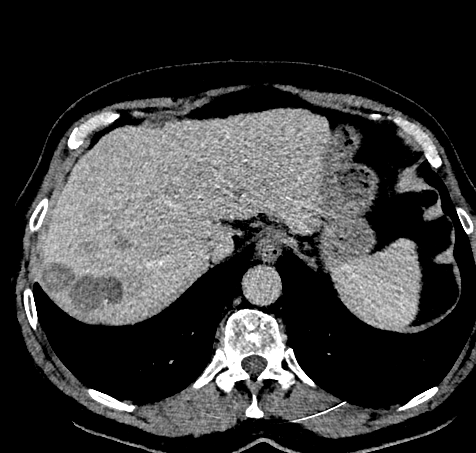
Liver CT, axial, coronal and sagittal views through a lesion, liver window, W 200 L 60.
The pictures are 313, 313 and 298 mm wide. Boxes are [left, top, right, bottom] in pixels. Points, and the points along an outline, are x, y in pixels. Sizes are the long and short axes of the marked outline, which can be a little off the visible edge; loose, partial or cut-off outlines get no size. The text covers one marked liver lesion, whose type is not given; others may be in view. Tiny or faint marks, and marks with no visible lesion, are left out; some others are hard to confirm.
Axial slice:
This slice shows a lobulated hypoattenuating mass lesion in the right lobe, posteriorly, about 56 x 24 mm overall. It measures about 50 HU against about 85 HU in the liver around it. It could be a cluster of lesions or two adjacent lesions that have merged. It lies within [41, 263, 123, 311].
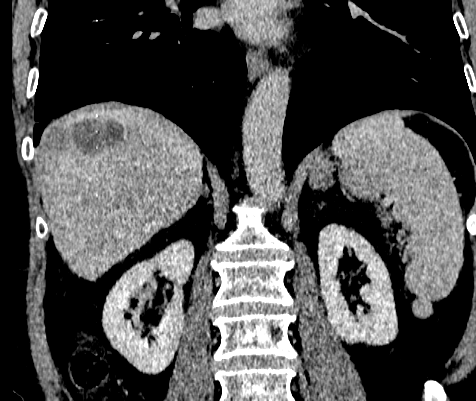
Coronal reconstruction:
53 x 25 mm. Position: [44, 119, 123, 155].
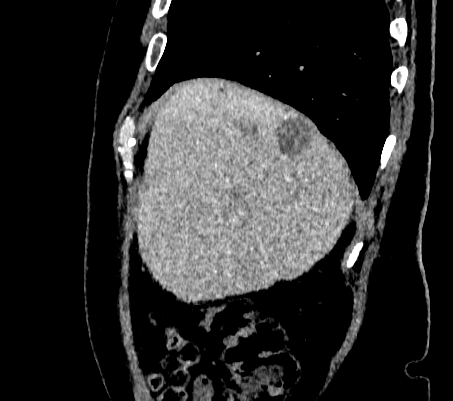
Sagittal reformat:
27 x 24 mm. Position: [276, 117, 312, 155].
IMPRESSION: The lesion is 5.5 x 3.3 x 2.6 cm in extent (transverse x anteroposterior x craniocaudal), about 17 mL.